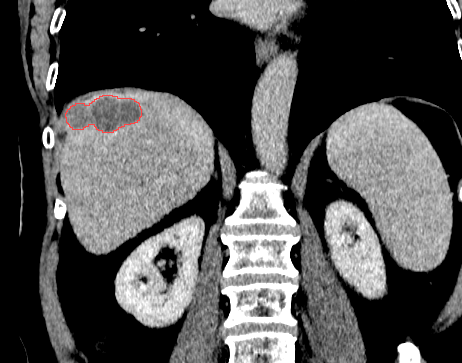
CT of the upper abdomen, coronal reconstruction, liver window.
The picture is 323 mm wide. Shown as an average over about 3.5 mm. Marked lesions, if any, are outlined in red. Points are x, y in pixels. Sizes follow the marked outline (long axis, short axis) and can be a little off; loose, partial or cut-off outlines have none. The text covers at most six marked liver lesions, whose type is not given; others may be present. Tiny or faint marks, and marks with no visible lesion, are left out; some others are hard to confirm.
On this image: There is a hypoattenuating mass in the right liver lobe, measuring about 5.2 x 2.5 cm. Its attenuation is about 55 HU; the adjacent liver is about 80 HU.
Conclusion: Hypoattenuating mass, 5.2 cm, in the right liver lobe.